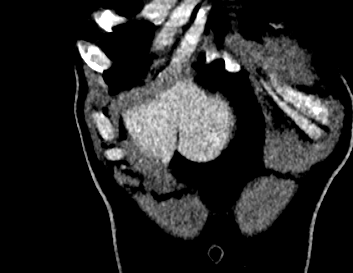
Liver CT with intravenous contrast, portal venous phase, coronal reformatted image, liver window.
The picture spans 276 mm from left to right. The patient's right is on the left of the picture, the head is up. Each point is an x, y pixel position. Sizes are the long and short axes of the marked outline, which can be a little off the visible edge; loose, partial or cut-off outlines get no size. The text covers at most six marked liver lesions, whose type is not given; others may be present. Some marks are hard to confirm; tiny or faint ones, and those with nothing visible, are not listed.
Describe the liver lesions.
A slightly hyperattenuating focal lesion is seen in the left lobe.
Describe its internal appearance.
Its attenuation is about 130 HU; the adjacent liver is about 115 HU.
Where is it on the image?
It lies at (212, 140).